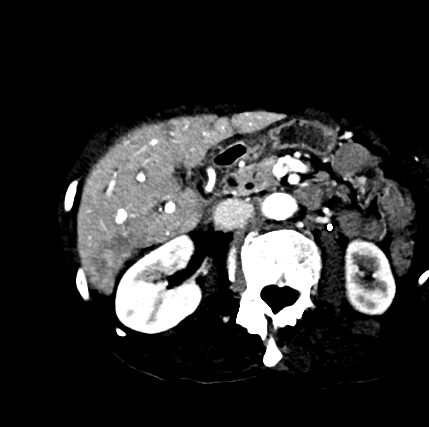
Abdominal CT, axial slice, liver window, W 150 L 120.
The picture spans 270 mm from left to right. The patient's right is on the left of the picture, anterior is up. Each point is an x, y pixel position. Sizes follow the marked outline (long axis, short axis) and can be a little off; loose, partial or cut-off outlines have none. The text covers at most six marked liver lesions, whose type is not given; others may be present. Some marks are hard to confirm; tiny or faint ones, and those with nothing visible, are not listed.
{"findings": "A faintly hypoattenuating lesion is seen in the right lobe.", "appearance": "It measures about 110 HU against about 125 HU in the liver around it.", "position": "(120, 245).", "impression": "Faintly hypoattenuating lesion in the right lobe."}